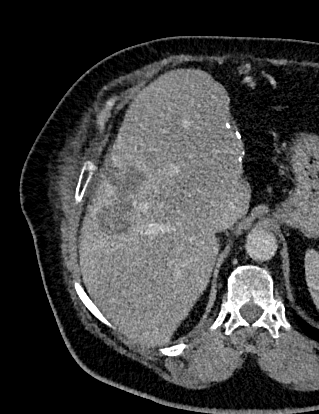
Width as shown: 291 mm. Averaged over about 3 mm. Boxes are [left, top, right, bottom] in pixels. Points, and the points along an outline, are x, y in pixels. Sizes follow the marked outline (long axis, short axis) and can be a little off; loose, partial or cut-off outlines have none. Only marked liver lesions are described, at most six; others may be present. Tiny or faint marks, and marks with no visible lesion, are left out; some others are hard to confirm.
CT of the upper abdomen, axial slice, soft-tissue window.
- Findings: Hypoattenuating mass in the right liver lobe, about 6.6 x 3.8 cm overall.
- Appearance: It is hypoattenuating to the liver parenchyma by about 40 HU (45 versus 85 HU). It could be a cluster of lesions or two adjacent lesions that have merged.
- Position: 107,166 113,166 121,169 132,166 143,172 145,175 145,179 138,189 129,196 132,205 132,223 126,232 107,233 103,231 98,225 96,217 97,212 103,206 111,204 116,200 115,188 101,178 101,173.
- Impression: Hypoattenuating mass in the right liver lobe, 6.6 cm on this slice.